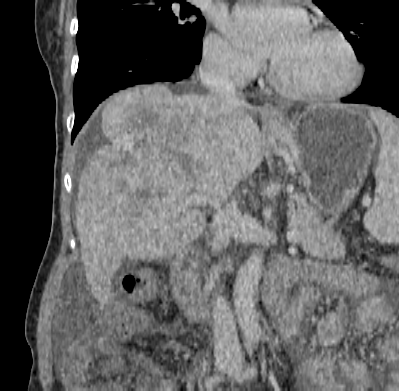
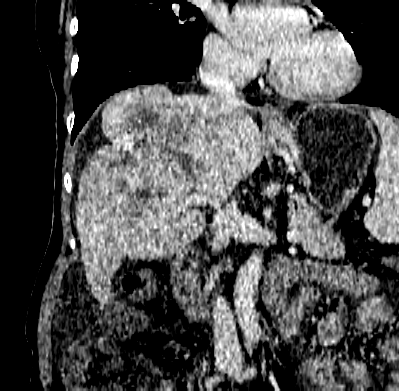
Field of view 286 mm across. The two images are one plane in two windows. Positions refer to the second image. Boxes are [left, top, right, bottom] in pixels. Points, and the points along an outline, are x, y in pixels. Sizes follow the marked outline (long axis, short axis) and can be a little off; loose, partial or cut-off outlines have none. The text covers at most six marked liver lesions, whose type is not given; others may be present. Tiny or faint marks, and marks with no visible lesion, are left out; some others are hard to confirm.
Abdominal CT, portal venous phase, coronal reformat, soft-tissue window, then liver window.
Description: Large hypoattenuating lesion in the right liver lobe. It is hypoattenuating to the liver parenchyma by about 20 HU (70 versus 90 HU). It shows heterogeneous contrast enhancement, from about 40 to 100 HU. It could be a cluster of lesions or two adjacent lesions that have merged. Location on the image: (153, 127).
Impression: Large hypoattenuating lesion in the right liver lobe on this plane.